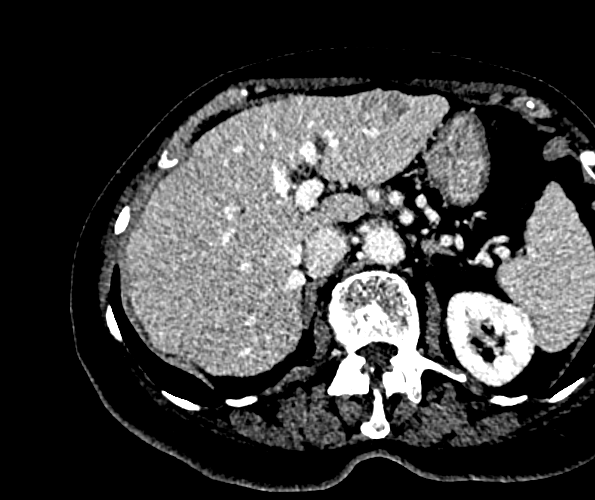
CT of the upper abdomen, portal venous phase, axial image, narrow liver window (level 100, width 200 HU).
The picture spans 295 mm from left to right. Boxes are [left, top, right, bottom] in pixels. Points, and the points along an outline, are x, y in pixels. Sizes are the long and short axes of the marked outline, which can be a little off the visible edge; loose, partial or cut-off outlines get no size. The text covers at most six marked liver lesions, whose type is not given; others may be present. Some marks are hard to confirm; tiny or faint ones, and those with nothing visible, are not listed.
Findings: Hypoattenuating lesion in the left hepatic lobe. Its attenuation is about 105 HU; the adjacent liver is about 130 HU. Position: (394, 107).
Impression: Hypoattenuating lesion in the left hepatic lobe on this slice.